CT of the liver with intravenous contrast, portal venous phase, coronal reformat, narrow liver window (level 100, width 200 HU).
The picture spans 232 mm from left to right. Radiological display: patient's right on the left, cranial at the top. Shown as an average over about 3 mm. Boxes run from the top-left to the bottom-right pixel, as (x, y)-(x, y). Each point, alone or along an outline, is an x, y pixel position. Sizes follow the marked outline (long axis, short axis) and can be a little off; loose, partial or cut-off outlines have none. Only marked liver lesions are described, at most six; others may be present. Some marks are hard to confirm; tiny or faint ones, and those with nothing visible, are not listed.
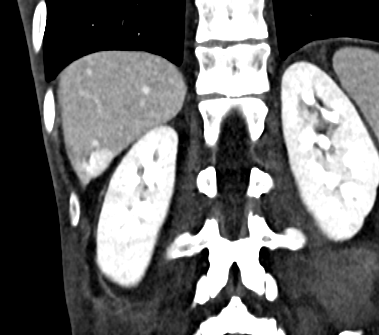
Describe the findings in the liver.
An oval hyperattenuating focal lesion is seen in the right lobe; it measures about 2.4 x 1.6 cm on this plane.
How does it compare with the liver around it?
It is hyperattenuating to the liver parenchyma by about 55 HU (175 versus 120 HU).
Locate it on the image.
Outline: (95, 149) (115, 149) (116, 152) (113, 158) (113, 163) (107, 166) (105, 171) (101, 174) (88, 174) (83, 171) (81, 167) (82, 157).